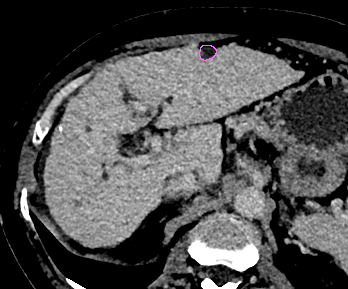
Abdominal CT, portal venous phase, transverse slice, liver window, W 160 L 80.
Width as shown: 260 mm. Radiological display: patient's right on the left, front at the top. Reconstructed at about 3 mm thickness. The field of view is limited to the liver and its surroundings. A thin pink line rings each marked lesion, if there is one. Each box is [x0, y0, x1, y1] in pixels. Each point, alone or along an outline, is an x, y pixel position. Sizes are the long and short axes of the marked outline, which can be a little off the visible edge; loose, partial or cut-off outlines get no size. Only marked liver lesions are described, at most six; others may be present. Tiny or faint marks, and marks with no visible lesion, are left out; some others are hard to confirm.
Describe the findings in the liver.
This slice shows a hypoattenuating focal lesion in the left hepatic lobe, abutting the liver capsule, about 1.2 x 1.0 cm.
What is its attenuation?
Its attenuation is about 20 HU; the adjacent liver is about 95 HU. It is well circumscribed.